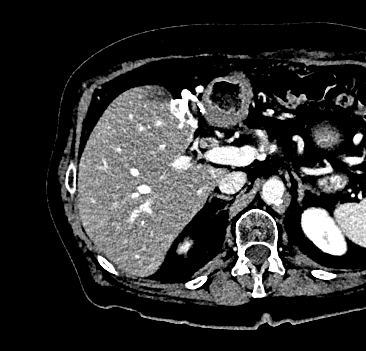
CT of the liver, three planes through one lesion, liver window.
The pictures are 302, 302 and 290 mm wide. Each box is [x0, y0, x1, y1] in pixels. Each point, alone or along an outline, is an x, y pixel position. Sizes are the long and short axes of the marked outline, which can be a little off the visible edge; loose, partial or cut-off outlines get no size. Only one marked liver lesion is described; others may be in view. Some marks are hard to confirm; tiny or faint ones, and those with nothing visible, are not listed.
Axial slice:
An oval hypoattenuating lesion is seen in the liver, subcapsular; it measures about 2.0 x 1.1 cm on this slice. It measures about 30 HU against about 70 HU in the liver around it. Its outline runs through 152,88 159,88 166,91 169,95 168,99 148,100 146,98 146,93 149,89.
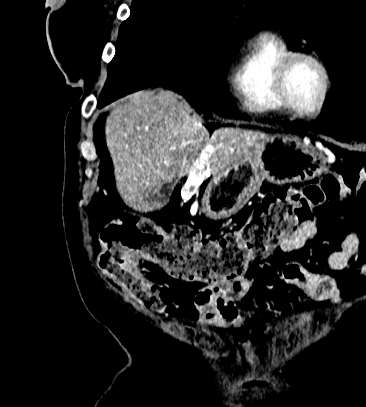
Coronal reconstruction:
2.3 x 1.1 cm. Its edge follows 164,184 167,184 170,188 170,193 165,199 152,202 147,201 145,199 145,196 149,191 158,190.
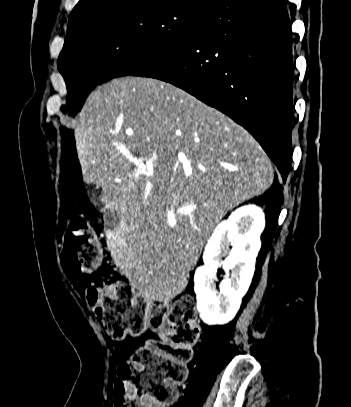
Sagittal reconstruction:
Location on the image: (95, 193).
Summary: Oval hypoattenuating lesion in the liver.